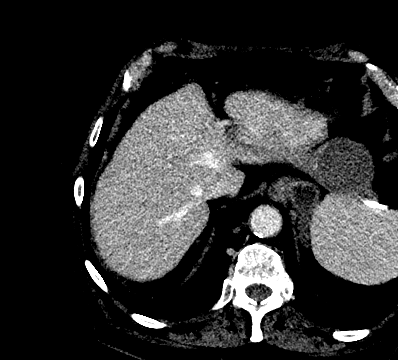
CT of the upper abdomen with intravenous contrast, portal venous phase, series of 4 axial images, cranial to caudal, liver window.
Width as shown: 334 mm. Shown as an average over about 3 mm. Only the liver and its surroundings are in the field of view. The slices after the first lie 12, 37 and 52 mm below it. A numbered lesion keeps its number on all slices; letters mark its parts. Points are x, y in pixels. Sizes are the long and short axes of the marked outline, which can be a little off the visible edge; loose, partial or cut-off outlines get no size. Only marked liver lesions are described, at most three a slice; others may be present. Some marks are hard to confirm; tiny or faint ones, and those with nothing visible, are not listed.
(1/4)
(1) This slice shows a poorly enhancing, hypoattenuating mass in the left liver lobe, about 58 x 47 mm. It measures about 45 HU against about 110 HU in the liver around it.
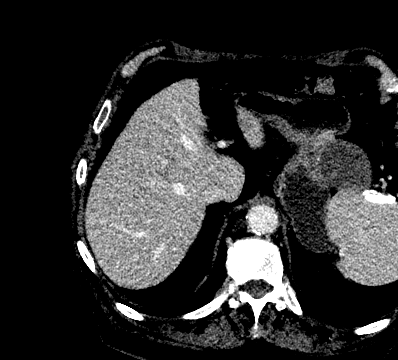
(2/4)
(1) Hypoattenuating, poorly enhancing mass in the left liver lobe. It measures about 50 HU against about 110 HU in the liver around it. Location on the image: (340, 164).
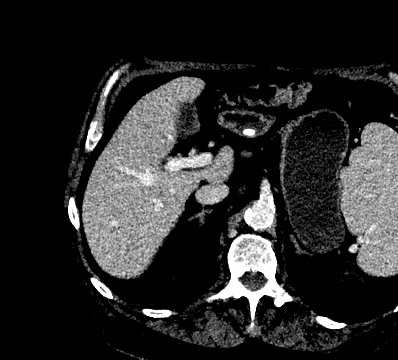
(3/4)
No liver lesion is outlined on this slice.
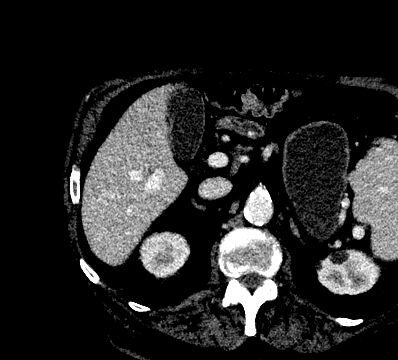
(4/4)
No marked lesion here.
Summary: One liver lesion is marked in the scan in the left lobe.